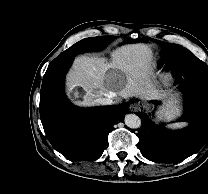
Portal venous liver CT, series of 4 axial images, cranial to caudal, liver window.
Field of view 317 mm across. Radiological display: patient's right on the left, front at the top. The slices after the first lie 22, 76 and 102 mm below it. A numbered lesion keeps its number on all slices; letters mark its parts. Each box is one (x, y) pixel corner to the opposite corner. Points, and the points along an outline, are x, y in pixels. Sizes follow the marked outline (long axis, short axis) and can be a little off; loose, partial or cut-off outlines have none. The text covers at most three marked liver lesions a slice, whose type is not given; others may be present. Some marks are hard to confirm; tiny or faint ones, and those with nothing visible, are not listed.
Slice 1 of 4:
At least two marked liver lesions are seen on this slice. (1) 3.9 x 3.8 cm round hypoattenuating lesion mainly in the left lobe, within (103, 68) to (126, 91). (2) Round poorly enhancing, hypoattenuating focal lesion, 2.5 x 2.5 cm, mostly in the right hepatic lobe, within (70, 86) to (85, 101). Lesion 1 is hypoattenuating to the liver parenchyma by about 30 HU (70 versus 100 HU).
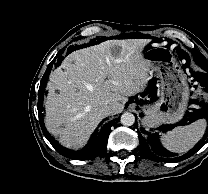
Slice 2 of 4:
At least three marked liver lesions are seen on this slice. (3) 2.5 x 1.9 cm hypoattenuating focal lesion in the left hepatic lobe, within (110, 42) to (121, 57). (4) Hypoattenuating lesion, 0.8 cm, in the right lobe, within (55, 89) to (59, 93). (5) 0.4 cm hypoattenuating focal lesion in the right liver lobe, anteriorly, within (62, 68) to (63, 70). Lesions 4 and 5 are too small to characterize. Lesion 3's attenuation is about 70 HU; the adjacent liver is about 100 HU.
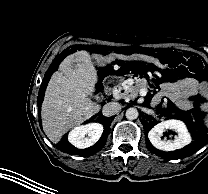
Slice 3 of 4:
(6) Hypoattenuating lesion in the liver. Its attenuation is about 75 HU; the adjacent liver is about 95 HU. Location on the image: (74, 65).
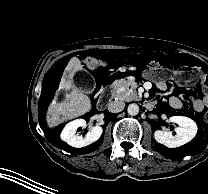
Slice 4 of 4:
At least three marked liver lesions are seen on this slice. (7) 3.0 x 1.7 cm poorly enhancing, hypoattenuating mass in the right hepatic lobe, within (55, 89) to (71, 102). (8) Hypoattenuating lesion, in the right liver lobe, at (67, 76). This slice passes near its lower end. (9) Hypoattenuating lesion, 0.6 cm, in the right hepatic lobe, within (59, 115) to (62, 117). Lesion 9 is too small to characterize. Lesion 7's attenuation is about 45 HU; the adjacent liver is about 95 HU.
Summary: More than 15 liver lesions are marked in the scan in both lobes. The largest has a longest axial diameter of 39 mm over all slices, spans 28 mm from top to bottom and holds about 20 mL.